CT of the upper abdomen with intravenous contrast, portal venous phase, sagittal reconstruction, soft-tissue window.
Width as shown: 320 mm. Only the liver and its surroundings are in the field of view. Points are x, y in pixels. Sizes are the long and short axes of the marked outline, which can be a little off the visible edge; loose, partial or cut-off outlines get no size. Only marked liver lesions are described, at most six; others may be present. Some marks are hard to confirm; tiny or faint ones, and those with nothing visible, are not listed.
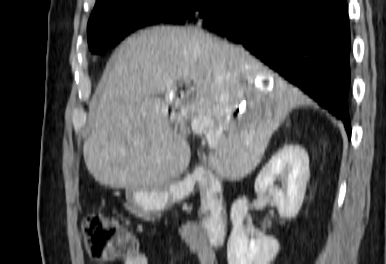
- Findings: This plane shows two marked liver lesions. (1) Large heterogeneous lesion in the right hepatic lobe, at (265, 95). (2) Hypoattenuating lesion, in the liver, at (182, 85).
- Appearance: Lesion 1's attenuation is heterogeneous, from about 50 to 215 HU. Its outline is notched, as when neighboring lesions touch. A markedly hyperattenuating focus of over 300 HU lies within it.
- Impression: Two liver lesions on this plane.